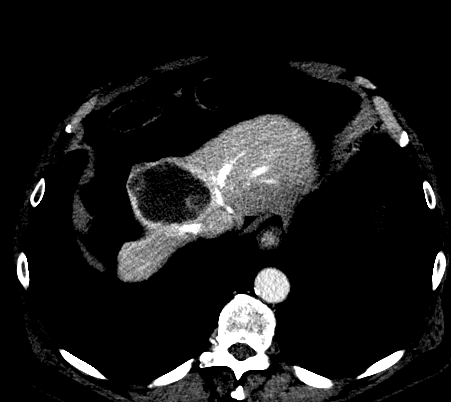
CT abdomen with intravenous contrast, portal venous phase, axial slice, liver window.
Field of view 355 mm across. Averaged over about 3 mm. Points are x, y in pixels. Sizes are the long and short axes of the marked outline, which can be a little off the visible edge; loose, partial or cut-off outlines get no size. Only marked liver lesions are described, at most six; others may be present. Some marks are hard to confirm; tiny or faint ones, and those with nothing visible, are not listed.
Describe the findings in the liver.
There is a poorly enhancing, hypoattenuating lesion in the liver, measuring about 66 by 48 mm.
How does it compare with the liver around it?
It measures about 40 HU against about 130 HU in the liver around it.